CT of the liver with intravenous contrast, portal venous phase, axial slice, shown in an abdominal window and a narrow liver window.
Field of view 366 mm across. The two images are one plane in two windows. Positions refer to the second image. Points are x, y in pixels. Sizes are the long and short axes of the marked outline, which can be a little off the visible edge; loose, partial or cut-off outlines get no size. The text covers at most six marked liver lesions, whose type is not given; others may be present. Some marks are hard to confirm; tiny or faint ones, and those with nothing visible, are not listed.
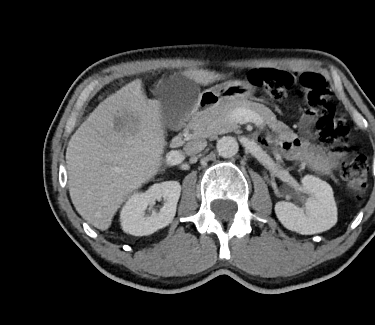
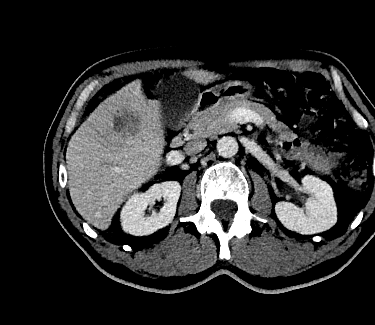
On this image: Round hypoattenuating, poorly enhancing focal lesion in the right hepatic lobe. This slice passes near its lower end. It measures about 60 HU against about 90 HU in the liver around it. Location on the image: (124, 121).
Summary: Round hypoattenuating, poorly enhancing focal lesion in the right hepatic lobe on this slice.